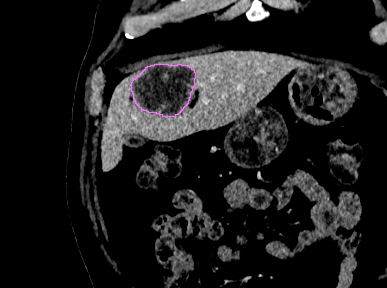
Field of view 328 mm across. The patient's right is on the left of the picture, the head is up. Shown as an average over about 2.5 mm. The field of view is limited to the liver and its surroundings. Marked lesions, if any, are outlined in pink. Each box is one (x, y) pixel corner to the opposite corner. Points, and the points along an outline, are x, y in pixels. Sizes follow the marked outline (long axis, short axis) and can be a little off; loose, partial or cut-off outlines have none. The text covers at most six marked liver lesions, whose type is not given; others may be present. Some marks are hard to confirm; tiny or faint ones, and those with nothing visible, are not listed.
Abdominal CT with intravenous contrast, portal venous phase, coronal reformatted image, liver window, W 180 L 100.
Description: Hypoattenuating, poorly enhancing lesion in the liver, about 55 x 46 mm. Its attenuation is about 40 HU; the adjacent liver is about 110 HU.
IMPRESSION: Hypoattenuating, poorly enhancing lesion in the liver, 5.5 cm on this plane.